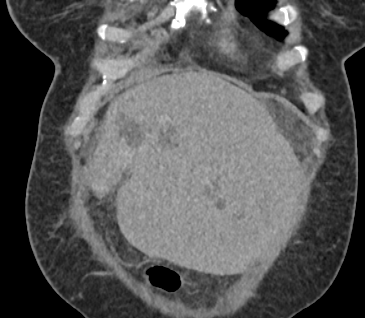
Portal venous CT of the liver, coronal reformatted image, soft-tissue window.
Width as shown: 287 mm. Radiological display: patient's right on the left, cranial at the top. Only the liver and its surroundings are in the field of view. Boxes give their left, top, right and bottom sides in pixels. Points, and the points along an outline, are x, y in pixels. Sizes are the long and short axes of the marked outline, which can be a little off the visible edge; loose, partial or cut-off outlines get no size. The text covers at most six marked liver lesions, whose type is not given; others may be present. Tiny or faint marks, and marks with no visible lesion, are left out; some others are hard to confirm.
On this image: There are five marked areas on this plane; they are parts of four liver lesions. (1) Poorly enhancing, hypoattenuating lesion, 30 x 19 mm, in the liver, outline (120, 113) (144, 127) (145, 137) (137, 147) (131, 147) (127, 144) (126, 140) (119, 134) (115, 121). (2) Hypoattenuating focal lesion, 18 x 17 mm, in the liver, outline (167, 127) (171, 127) (175, 132) (177, 144) (175, 147) (172, 148) (162, 148) (157, 142) (159, 132) (161, 130) (165, 130). (3a) Hypoattenuating part, in the liver, at (208, 191). Only its margin lies in this plane. (3b) Hypoattenuating part, in the liver, at (220, 203). This plane passes near its edge. (4) Hypoattenuating lesion in the liver, at (240, 216). This plane passes near its edge. Lesion 1's attenuation is about 45 HU; the adjacent liver is about 85 HU.
Summary: Multiple liver lesions, up to 3.0 cm here. All are hypoattenuating to the liver.